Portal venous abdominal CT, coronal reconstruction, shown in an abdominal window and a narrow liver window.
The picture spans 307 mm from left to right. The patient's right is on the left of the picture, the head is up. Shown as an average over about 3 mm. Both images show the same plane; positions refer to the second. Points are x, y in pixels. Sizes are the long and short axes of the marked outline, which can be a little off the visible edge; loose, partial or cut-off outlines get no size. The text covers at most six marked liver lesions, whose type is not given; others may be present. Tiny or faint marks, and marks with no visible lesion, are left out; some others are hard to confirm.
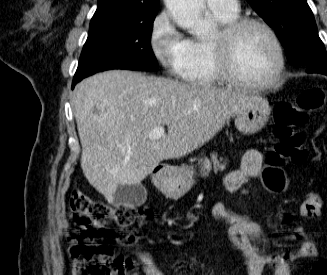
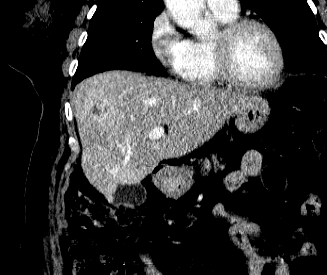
Findings: A poorly enhancing, hypoattenuating lesion is seen in the right hepatic lobe; it measures about 11 by 8 mm on this plane. It is hypoattenuating to the liver parenchyma by about 50 HU (50 versus 100 HU). Position: (96, 111).
Summary: Poorly enhancing, hypoattenuating lesion, 1.1 cm, in the right hepatic lobe.